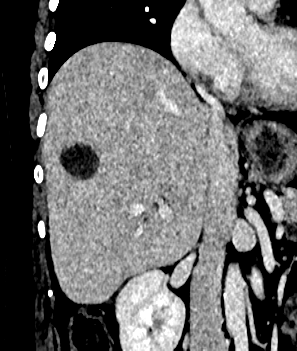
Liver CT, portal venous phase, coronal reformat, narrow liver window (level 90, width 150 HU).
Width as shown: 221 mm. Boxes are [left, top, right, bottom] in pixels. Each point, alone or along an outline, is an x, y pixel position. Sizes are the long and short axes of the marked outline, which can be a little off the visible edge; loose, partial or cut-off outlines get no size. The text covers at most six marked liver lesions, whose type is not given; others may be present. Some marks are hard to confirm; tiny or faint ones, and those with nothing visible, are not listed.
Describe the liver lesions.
There is a rounded hypoattenuating lesion in the right liver lobe, measuring about 30 x 26 mm.
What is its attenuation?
It measures about 30 HU against about 105 HU in the liver around it. It is well circumscribed.
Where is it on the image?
Its outline runs through 74,144 88,145 96,153 98,160 97,168 94,174 89,178 78,178 77,176 70,174 61,162 60,155 63,149.